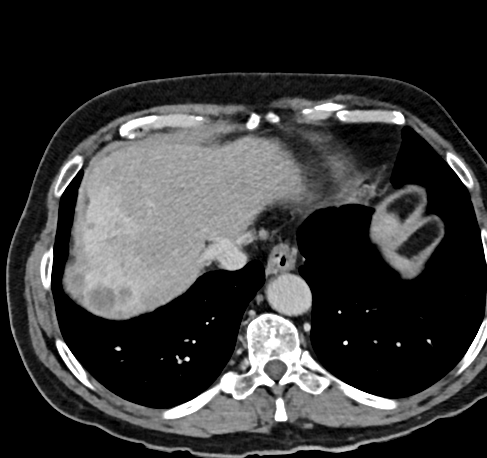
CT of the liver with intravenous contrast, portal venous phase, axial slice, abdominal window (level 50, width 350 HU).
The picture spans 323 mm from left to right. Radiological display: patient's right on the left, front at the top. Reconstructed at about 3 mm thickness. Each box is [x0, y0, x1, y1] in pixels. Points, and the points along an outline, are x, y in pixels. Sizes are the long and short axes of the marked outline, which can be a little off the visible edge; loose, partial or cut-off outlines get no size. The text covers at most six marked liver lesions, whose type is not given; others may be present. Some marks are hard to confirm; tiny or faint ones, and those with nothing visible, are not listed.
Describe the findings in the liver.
This slice shows two marked areas that join into one lesion outside it. (1a) Hypoattenuating part, 2.7 x 1.6 cm, in the right liver lobe, posteriorly, outline 98,287 109,288 115,292 125,289 128,291 128,295 119,299 110,309 98,310 91,305 89,299 92,290. (1b) Hypoattenuating part, 0.9 cm, in the right liver lobe, outline 74,274 80,274 82,276 82,282 80,285 74,286 70,282 70,278.
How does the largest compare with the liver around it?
Part 1a measures about 60 HU against about 115 HU in the liver around it.